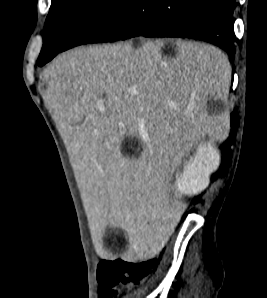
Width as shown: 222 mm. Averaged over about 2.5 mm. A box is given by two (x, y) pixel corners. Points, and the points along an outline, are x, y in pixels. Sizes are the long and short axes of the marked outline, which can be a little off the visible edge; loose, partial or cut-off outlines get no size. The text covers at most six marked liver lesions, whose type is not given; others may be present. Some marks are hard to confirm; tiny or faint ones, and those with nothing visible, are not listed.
Liver CT, sagittal reconstruction, liver window, W 150 L 90.
- Findings: Six focal liver lesions are marked on this plane. (1) 27 x 23 mm rounded hypoattenuating lesion in the right lobe, outline (106, 226) (116, 226) (117, 228) (120, 228) (125, 231) (128, 237) (129, 246) (124, 253) (116, 256) (115, 254) (105, 250) (102, 244) (102, 236). (2) Round hypoattenuating lesion, 22 x 20 mm, in the right lobe, outline (126, 135) (134, 135) (139, 137) (143, 147) (143, 151) (139, 157) (128, 158) (123, 156) (120, 150) (120, 145) (123, 137). (3) 17 x 15 mm rounded hypoattenuating lesion in the right hepatic lobe, toward the back, outline (209, 96) (213, 96) (214, 98) (223, 101) (224, 109) (221, 112) (210, 113) (208, 111) (207, 99). (4) Hypoattenuating focal lesion, 15 x 14 mm, in the right lobe, outline (169, 41) (175, 43) (177, 47) (176, 56) (172, 58) (164, 57) (161, 53) (161, 48) (166, 42). (5) 10 x 8 mm hypoattenuating lesion in the right liver lobe, subcapsular, outline (134, 39) (140, 39) (142, 41) (142, 44) (136, 48) (133, 47) (132, 41). (6) Hypoattenuating lesion in the liver, at (43, 85). Only its margin lies in this plane.
- Appearance: Lesion 1's attenuation is about 45 HU; the adjacent liver is about 100 HU.
- Impression: Multiple liver lesions, up to 2.7 cm here. All are hypoattenuating to the liver.